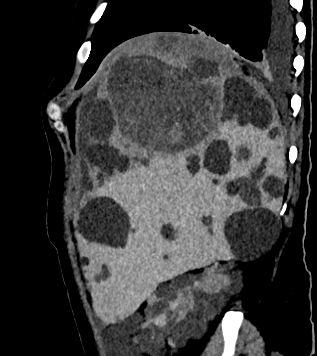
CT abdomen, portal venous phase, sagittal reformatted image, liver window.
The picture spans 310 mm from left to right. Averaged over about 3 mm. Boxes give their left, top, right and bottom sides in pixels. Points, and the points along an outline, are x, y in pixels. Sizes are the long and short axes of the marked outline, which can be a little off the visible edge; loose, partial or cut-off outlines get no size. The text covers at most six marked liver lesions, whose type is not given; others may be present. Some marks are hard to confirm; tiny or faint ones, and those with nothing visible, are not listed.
{"findings": "There are ten marked areas on this plane; they are parts of six liver lesions. (1a) Large hypoattenuating part mainly in the right lobe, at (157, 106). (1b) Hypoattenuating part in the right liver lobe, subcapsular, 99 by 54 mm overall, within left=223, top=160, right=282, bottom=257. (1c) Hypoattenuating part, 60 by 48 mm, mostly in the right hepatic lobe, within left=77, top=196, right=129, bottom=247. (1d) Hypoattenuating part, 46 by 33 mm overall, in the right hepatic lobe, toward the back, within left=190, top=139, right=230, bottom=184. (2) 18 by 13 mm ovoid hypoattenuating focal lesion in the right lobe, within left=161, top=224, right=175, bottom=240. (3) 18 by 10 mm oval hypoattenuating lesion in the right liver lobe, anteriorly, within left=96, top=264, right=109, bottom=281.", "appearance": "Part 1a is hypoattenuating to the liver parenchyma by about 35 HU (25 versus 60 HU). It could be a cluster of lesions or two adjacent lesions that have merged.", "impression": "Multiple liver lesions in the right lobe. All are hypoattenuating to the liver."}